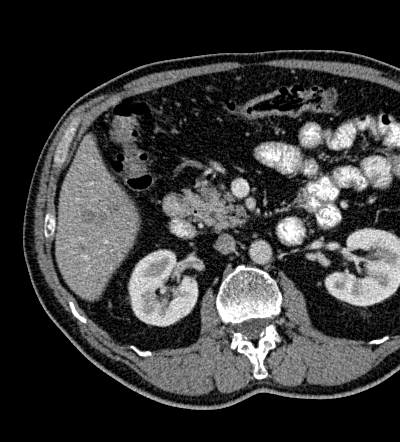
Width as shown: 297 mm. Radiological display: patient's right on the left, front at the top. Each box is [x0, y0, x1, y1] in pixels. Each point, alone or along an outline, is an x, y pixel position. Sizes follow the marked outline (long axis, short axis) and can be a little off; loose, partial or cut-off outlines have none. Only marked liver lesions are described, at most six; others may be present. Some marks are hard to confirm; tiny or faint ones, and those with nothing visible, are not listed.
CT of the upper abdomen with intravenous contrast, portal venous phase, axial image, soft-tissue window, W 360 L 60.
This slice shows at least two marked areas that join into one lesion outside it. (1a) Hypoattenuating, poorly enhancing part, in the right liver lobe, at (88, 216). This slice passes near its lower end. (1b) Hypoattenuating part, in the right lobe, at (112, 207). This slice passes near its lower end. Part 1a measures about 55 HU against about 85 HU in the liver around it.